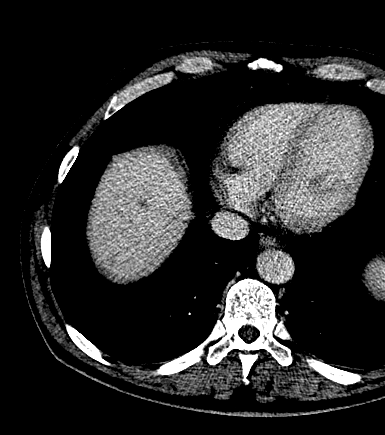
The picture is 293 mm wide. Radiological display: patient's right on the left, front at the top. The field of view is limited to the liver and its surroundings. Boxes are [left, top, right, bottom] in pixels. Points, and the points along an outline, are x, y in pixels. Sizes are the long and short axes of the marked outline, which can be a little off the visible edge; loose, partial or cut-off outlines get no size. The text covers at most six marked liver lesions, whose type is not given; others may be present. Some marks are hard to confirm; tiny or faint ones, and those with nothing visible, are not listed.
CT of the upper abdomen with intravenous contrast, portal venous phase, transverse slice, liver window.
Findings: Hypoattenuating focal lesion in the right lobe, about 0.7 x 0.5 cm. It is too small to characterize. Its bounding box is [140, 201, 148, 207].
Summary: Hypoattenuating focal lesion, 7 mm, in the right lobe.